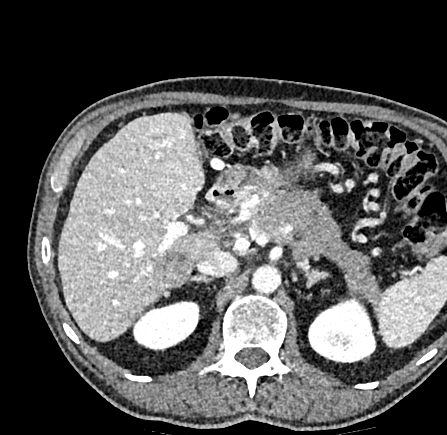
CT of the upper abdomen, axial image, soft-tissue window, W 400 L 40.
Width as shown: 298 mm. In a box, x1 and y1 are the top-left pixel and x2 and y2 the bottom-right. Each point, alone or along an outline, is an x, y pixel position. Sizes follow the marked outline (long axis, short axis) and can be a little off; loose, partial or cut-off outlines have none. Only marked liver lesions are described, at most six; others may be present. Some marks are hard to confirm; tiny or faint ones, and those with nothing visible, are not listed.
Findings: Two focal liver lesions are marked on this slice. (1) Round hypoattenuating lesion, 25 x 24 mm, in the right hepatic lobe, subcapsular, outline 172,248 177,248 184,251 190,260 189,272 186,278 179,284 168,283 160,277 155,270 155,266 161,256 167,250. (2) Hypoattenuating focal lesion, in the liver, at (159, 138). Lesion 1 is hypoattenuating to the liver parenchyma by about 45 HU (90 versus 135 HU). Its attenuation is heterogeneous, from about 40 to 135 HU.
Summary: Multiple liver lesions, up to 2.5 cm here.